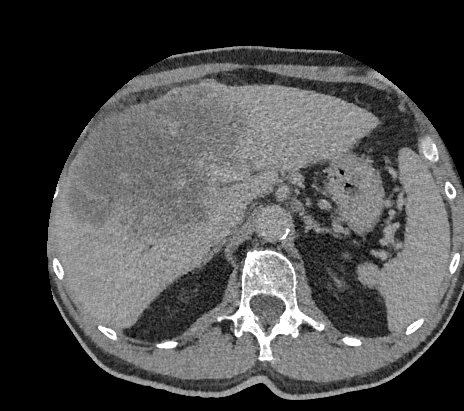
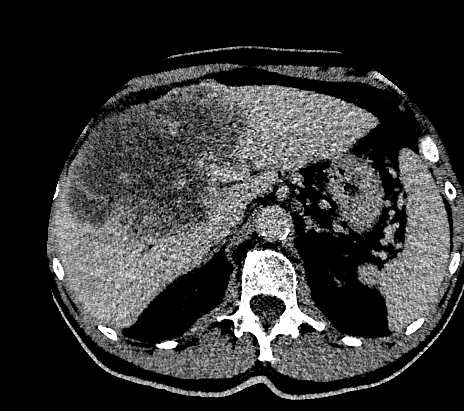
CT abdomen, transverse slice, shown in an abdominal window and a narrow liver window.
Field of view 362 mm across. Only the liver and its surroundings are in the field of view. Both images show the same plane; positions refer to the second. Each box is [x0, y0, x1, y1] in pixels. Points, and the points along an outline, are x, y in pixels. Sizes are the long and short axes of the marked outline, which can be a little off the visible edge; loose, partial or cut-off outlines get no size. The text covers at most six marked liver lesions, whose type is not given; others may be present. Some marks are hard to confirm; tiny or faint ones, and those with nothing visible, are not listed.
This slice shows a hypoattenuating lesion in the liver, about 158 by 106 mm. Its attenuation is about 40 HU; the adjacent liver is about 75 HU. It lies within [67, 86, 247, 239].